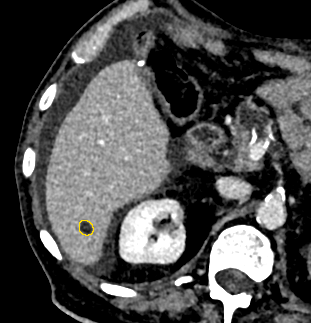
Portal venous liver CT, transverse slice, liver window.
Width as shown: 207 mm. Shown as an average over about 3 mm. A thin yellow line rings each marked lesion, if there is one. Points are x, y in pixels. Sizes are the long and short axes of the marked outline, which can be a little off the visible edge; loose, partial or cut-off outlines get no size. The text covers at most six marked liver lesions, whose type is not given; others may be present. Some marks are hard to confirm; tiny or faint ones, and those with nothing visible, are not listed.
Description: A hypoattenuating lesion is seen in the right hepatic lobe, toward the back; it measures about 10 x 8 mm on this slice. Its attenuation is about 10 HU; the adjacent liver is about 90 HU. Its margin is well defined.
IMPRESSION: Hypoattenuating lesion in the right hepatic lobe, 1.0 cm on this slice.